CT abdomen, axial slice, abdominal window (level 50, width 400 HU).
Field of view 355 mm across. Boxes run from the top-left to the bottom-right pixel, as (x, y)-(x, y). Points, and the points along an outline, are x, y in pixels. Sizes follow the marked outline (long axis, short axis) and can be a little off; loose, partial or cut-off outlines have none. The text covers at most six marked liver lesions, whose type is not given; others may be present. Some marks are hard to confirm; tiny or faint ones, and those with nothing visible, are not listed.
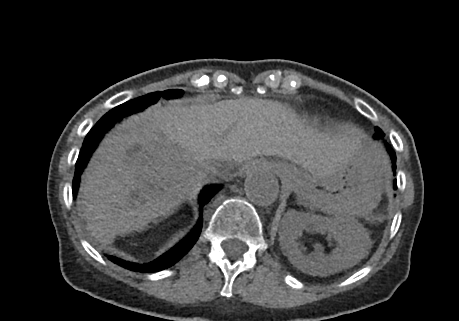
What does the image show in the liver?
A lobulated mass lesion is seen mainly in the right lobe.
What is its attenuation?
It may consist of adjoining lesions.
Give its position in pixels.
Location on the image: (154, 169).